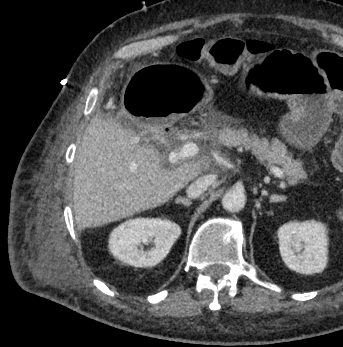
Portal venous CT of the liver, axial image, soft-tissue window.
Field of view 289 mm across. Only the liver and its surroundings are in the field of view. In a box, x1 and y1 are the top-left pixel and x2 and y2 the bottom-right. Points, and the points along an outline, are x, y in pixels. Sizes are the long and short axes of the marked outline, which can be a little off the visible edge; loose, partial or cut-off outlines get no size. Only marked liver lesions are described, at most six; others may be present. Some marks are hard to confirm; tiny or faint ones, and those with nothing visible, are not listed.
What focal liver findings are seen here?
No marked lesion here. The liver measures about 100 HU.